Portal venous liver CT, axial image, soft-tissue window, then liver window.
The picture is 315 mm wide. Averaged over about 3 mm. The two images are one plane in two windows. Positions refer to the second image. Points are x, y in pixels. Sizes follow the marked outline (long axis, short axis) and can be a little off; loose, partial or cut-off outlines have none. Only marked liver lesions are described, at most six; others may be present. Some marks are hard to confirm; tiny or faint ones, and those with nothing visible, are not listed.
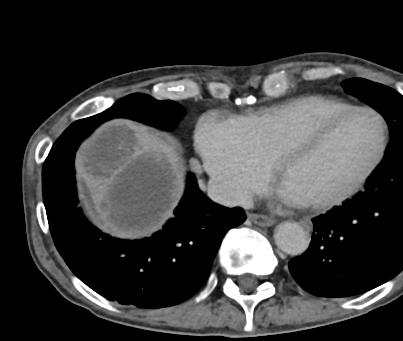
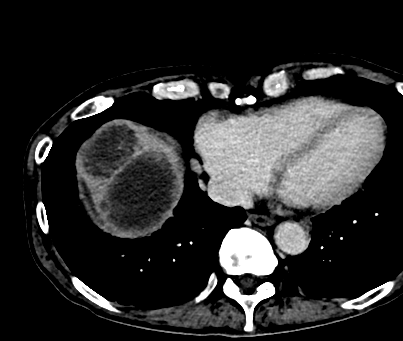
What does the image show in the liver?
There is a hypoattenuating mass mostly in the right hepatic lobe, abutting the liver capsule, measuring about 8.8 x 6.5 cm.
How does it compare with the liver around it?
It is hypoattenuating to the liver parenchyma by about 65 HU (30 versus 95 HU).